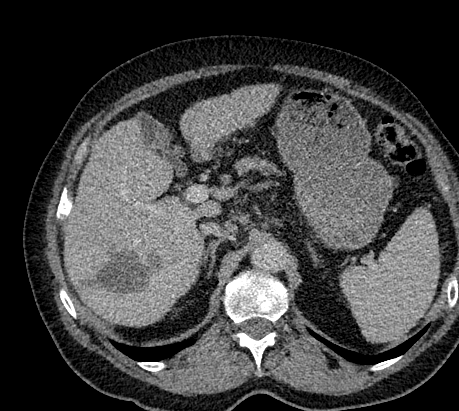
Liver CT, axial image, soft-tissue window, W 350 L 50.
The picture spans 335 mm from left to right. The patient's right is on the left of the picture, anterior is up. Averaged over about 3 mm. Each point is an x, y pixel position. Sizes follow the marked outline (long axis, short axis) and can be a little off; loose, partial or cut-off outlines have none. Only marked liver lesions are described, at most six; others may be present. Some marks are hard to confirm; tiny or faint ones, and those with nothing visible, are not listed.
On this image: Hypoattenuating mass lesion in the right hepatic lobe, posteriorly, about 5.0 x 3.3 cm. Its attenuation is about 30 HU; the adjacent liver is about 85 HU.
Conclusion: Hypoattenuating mass lesion in the right hepatic lobe, up to 5.0 cm here.